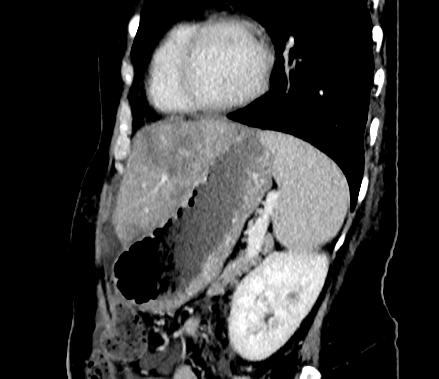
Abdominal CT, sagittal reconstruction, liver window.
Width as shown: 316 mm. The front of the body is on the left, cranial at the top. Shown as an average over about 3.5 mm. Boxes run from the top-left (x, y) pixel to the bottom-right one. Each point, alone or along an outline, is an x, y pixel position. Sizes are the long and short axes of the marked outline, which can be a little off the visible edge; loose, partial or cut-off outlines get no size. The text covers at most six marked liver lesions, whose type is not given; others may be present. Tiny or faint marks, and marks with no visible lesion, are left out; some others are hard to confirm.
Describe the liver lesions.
A lobulated mildly hypoattenuating mass lesion is seen in the left hepatic lobe; it measures about 51 x 41 mm overall on this plane.
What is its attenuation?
Its attenuation is about 55 HU; the adjacent liver is about 65 HU. Its outline is notched, as when neighboring lesions touch.
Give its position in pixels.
Its edge follows 175,123 178,123 183,128 195,125 201,129 202,138 195,147 204,161 204,167 196,177 183,178 170,175 163,167 145,163 139,152 140,137 146,130 166,140 171,134 172,126.